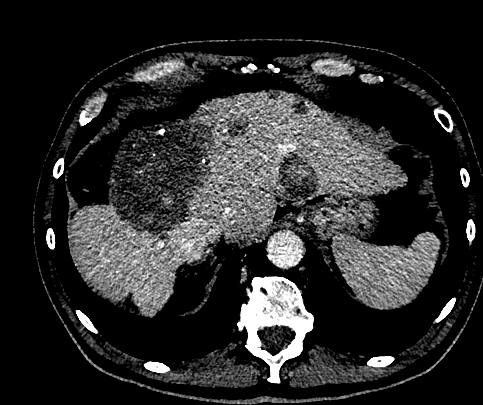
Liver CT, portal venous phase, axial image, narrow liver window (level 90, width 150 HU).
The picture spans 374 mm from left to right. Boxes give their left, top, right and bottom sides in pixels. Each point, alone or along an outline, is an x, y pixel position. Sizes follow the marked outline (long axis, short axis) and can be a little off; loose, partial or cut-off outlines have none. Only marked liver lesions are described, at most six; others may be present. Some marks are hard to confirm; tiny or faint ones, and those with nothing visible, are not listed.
Findings: At least five marked liver lesions are seen on this slice. (1) 94 by 68 mm hypoattenuating mass lesion mostly in the right hepatic lobe, subcapsular, within left=110, top=122, right=203, bottom=235. (2) Hypoattenuating mass, 36 by 28 mm, in the left lobe, within left=279, top=153, right=317, bottom=197. (3) 18 by 14 mm poorly enhancing, hypoattenuating lesion in the left liver lobe, within left=228, top=117, right=248, bottom=136. (4) Hypoattenuating focal lesion, 13 by 10 mm, in the left lobe, within left=293, top=98, right=307, bottom=113. (5) Hypoattenuating focal lesion in the left hepatic lobe, at (273, 95). This slice passes near its upper end. Lesion 1's attenuation is about 40 HU; the adjacent liver is about 95 HU. A markedly hyperattenuating focus of over 500 HU lies within it at (161, 129).
Impression: Multiple liver lesions in both lobes, up to 9.4 cm here. All are hypoattenuating to the liver.